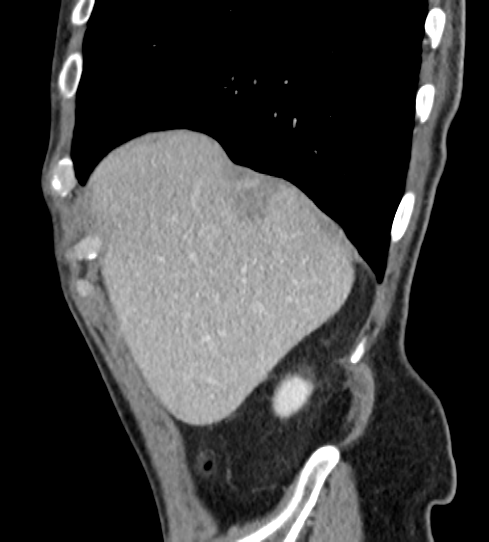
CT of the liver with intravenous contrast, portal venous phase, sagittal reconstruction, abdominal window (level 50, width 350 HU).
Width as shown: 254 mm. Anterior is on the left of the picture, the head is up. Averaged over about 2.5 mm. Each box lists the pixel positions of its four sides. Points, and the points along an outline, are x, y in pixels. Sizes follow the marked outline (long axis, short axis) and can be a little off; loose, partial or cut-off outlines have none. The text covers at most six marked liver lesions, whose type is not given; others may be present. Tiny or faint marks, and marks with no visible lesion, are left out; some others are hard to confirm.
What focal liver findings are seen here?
An oval hypoattenuating lesion is seen in the right lobe, subcapsular; it measures about 28 x 20 mm on this plane.
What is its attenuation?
Its attenuation is about 70 HU; the adjacent liver is about 100 HU.
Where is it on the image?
Location on the image: left=233, top=177, right=280, bottom=221.